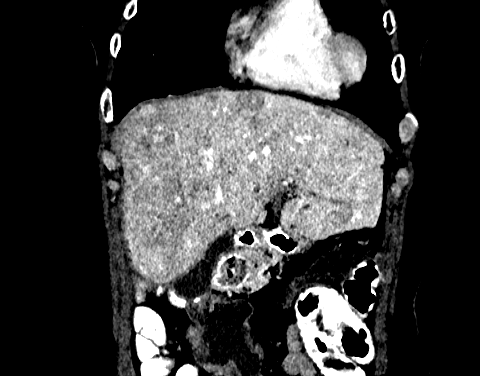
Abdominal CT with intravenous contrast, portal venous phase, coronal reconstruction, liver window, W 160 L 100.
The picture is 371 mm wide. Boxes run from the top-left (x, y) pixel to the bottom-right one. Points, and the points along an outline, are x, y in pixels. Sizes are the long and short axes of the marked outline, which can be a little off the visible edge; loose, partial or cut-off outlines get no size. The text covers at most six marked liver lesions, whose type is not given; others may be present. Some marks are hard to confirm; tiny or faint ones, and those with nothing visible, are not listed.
- Findings: At least four marked liver lesions are seen on this plane. (1) Hypoattenuating lesion in the left liver lobe, 33 x 26 mm overall, outline 243,91 256,91 263,94 263,104 261,108 256,112 262,119 263,124 262,127 257,128 256,130 255,128 250,126 250,118 254,114 253,111 242,109 238,113 235,113 231,109 236,94. (2) Hypoattenuating lesion in the left liver lobe, at (220, 218). (3) 13 x 13 mm hypoattenuating lesion in the left lobe, outline 335,211 344,211 347,213 348,219 346,223 334,223 333,212. (4) 9 x 6 mm hypoattenuating lesion in the left liver lobe, outline 321,109 328,109 330,111 329,117 325,117 324,115 320,114.
- Appearance: Lesion 1's attenuation is about 105 HU; the adjacent liver is about 135 HU. It may consist of adjoining lesions.
- Impression: Multiple liver lesions in the left lobe, up to 3.3 cm here. All are hypoattenuating to the liver.